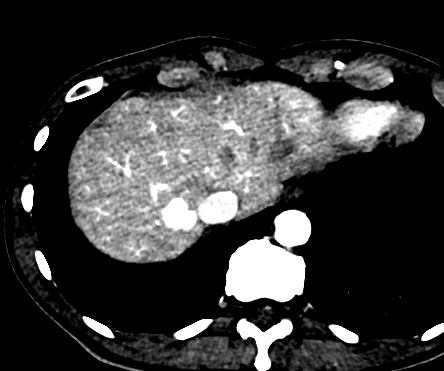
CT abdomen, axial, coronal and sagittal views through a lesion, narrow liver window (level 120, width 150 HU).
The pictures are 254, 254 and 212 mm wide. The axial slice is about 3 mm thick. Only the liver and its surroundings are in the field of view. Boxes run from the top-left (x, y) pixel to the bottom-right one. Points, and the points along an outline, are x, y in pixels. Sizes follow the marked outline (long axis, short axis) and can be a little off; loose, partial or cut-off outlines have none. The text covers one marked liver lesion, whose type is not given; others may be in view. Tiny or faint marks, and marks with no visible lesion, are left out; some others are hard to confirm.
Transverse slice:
This slice shows a markedly hyperattenuating focal lesion mainly in the right lobe, about 22 by 18 mm. Its bounding box is (161, 198) to (196, 229).
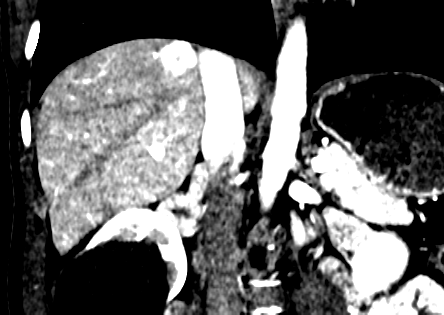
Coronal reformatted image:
22 by 21 mm. It lies within (160, 40) to (196, 74).
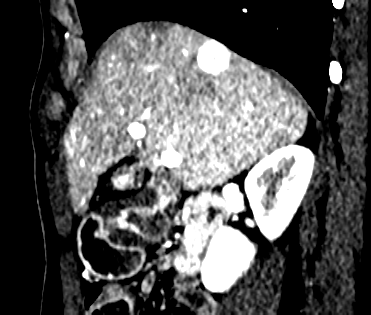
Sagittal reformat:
21 by 20 mm. Position: (197, 40) to (230, 74).
IMPRESSION: The lesion spans 22 mm transverse, 21 mm anteroposterior and 20 mm craniocaudal, volume about 4.3 mL.